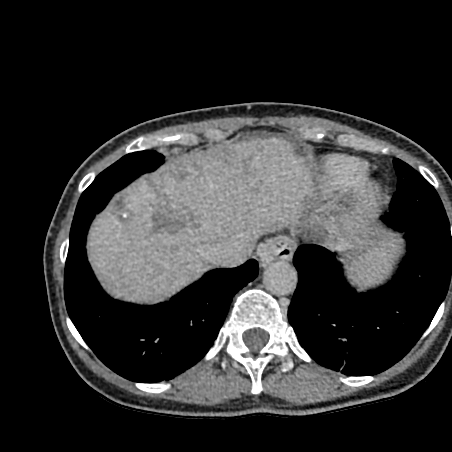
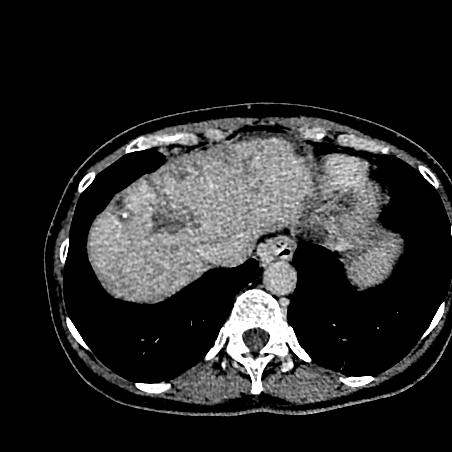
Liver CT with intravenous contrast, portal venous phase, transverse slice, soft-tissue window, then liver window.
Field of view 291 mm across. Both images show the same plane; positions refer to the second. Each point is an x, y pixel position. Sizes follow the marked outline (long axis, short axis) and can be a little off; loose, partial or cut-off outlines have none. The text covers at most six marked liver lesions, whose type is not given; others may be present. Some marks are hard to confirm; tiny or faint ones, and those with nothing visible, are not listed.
- Findings: There are four marked areas on this slice; they are parts of two liver lesions. (1a) Hypoattenuating part, in the liver, at (163, 217). This slice passes near its upper end. (1b) Oval hypoattenuating part in the liver, at (181, 172). It is larger on the slices below. (1c) Part, in the right liver lobe, at (131, 217). It is larger on the slices below. (2) Hypoattenuating lesion in the left hepatic lobe, at (246, 162).
- Appearance: Part 1a is hypoattenuating to the liver parenchyma by about 30 HU (65 versus 95 HU). It is partially enhancing, ranging from about 35 to 100 HU.
- Impression: Multiple liver lesions in both lobes.